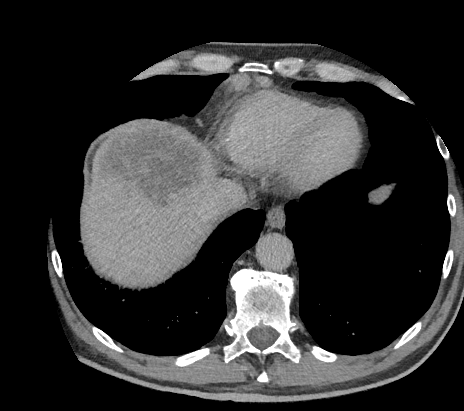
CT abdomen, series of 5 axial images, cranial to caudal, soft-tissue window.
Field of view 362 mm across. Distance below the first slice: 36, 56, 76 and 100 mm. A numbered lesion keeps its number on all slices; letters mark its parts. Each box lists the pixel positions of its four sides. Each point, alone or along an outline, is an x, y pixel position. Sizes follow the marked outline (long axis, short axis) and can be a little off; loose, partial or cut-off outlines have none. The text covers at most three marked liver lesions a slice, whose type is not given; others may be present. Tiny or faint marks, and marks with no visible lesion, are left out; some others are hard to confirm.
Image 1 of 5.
(1) A large oval hypoattenuating mass is seen mostly in the right hepatic lobe. This slice passes near its upper end. It is hypoattenuating to the liver parenchyma by about 35 HU (50 versus 85 HU). It lies at (163, 167).
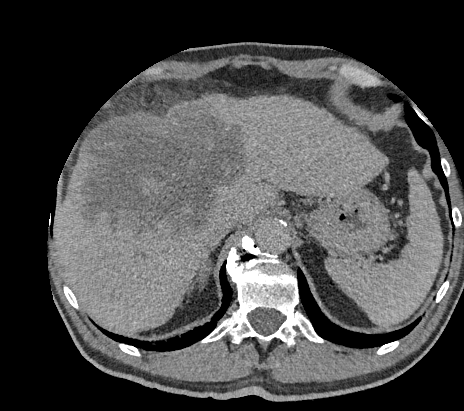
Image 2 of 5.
(1) This slice shows a hypoattenuating mass in the liver, about 142 x 107 mm. It measures about 35 HU against about 80 HU in the liver around it. Its bounding box is left=79, top=103, right=245, bottom=237.
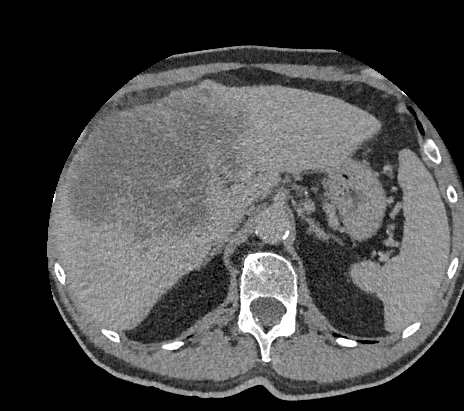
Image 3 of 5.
(1) Hypoattenuating mass in the liver, about 158 x 108 mm. Its attenuation is about 40 HU; the adjacent liver is about 75 HU. It lies within left=67, top=88, right=248, bottom=241.
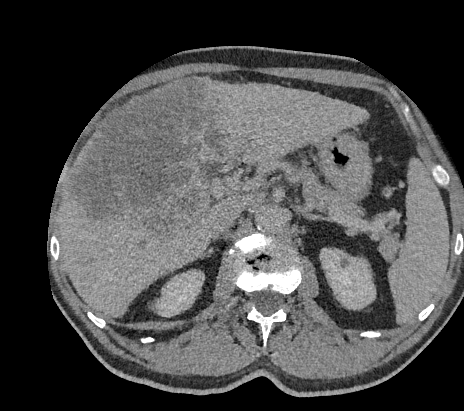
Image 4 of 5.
(1) A hypoattenuating lesion is seen mainly in the right lobe; it measures about 142 x 100 mm on this slice. Its attenuation is about 35 HU; the adjacent liver is about 75 HU. Location on the image: left=67, top=78, right=230, bottom=239.
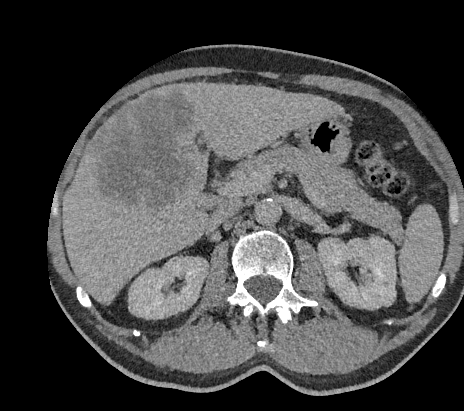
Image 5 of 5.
(1) Hypoattenuating lesion mostly in the right hepatic lobe, about 101 x 80 mm. It is hypoattenuating to the liver parenchyma by about 35 HU (40 versus 75 HU). Its bounding box is left=91, top=92, right=194, bottom=210.
Conclusion: One liver lesion is marked in the scan in the right lobe. It is 14.3 x 12.9 x 15.0 cm in extent (transverse x anteroposterior x craniocaudal), about 1,000 mL.